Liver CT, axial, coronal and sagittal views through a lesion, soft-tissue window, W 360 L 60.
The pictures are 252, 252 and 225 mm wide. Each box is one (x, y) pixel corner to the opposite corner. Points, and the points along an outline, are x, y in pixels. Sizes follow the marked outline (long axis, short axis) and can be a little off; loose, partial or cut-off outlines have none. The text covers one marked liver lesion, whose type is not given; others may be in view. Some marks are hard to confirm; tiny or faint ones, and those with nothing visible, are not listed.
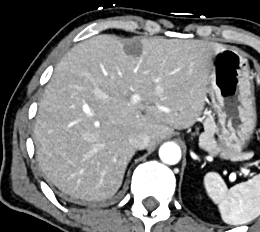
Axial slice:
There is a rounded hypoattenuating lesion in the left hepatic lobe, measuring about 19 x 18 mm. Its attenuation is about 50 HU; the adjacent liver is about 120 HU. It is well circumscribed. Its edge follows 130,39 138,39 140,41 142,46 140,55 133,56 127,54 125,52 124,45.
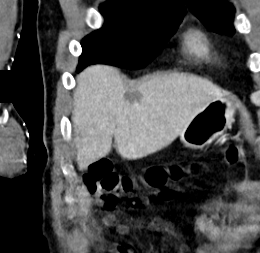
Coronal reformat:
18 x 14 mm. Its outline runs through 129,89 136,89 141,93 142,96 139,102 132,103 125,99 124,93.
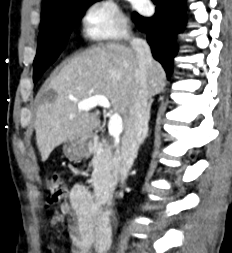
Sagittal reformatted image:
19 x 15 mm. Its outline runs through 43,89 53,89 56,92 55,99 50,102 41,103 38,99 38,96 39,93.
IMPRESSION: The lesion has a longest axial diameter of 19 mm over all slices, spans 15 mm from top to bottom and holds about 2.7 mL.